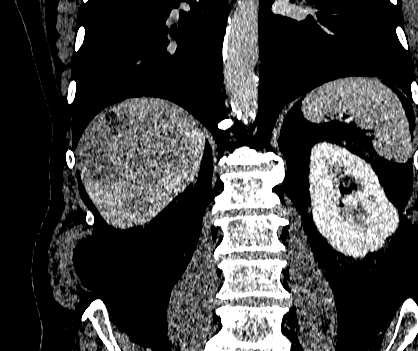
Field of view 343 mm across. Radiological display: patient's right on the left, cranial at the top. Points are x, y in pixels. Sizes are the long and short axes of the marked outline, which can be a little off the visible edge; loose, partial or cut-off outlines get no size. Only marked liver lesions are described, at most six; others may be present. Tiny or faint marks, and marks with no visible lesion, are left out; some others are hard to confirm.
Portal venous CT of the liver, coronal reformatted image, liver window, W 160 L 80.
- Findings: There is a large heterogeneously enhancing mass in the right liver lobe, abutting the liver capsule.
- Position: (136, 150).
- Impression: Large heterogeneously enhancing mass in the right liver lobe on this plane.